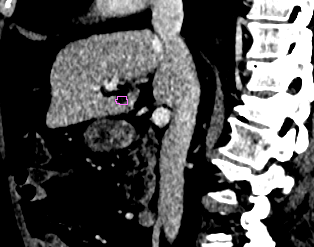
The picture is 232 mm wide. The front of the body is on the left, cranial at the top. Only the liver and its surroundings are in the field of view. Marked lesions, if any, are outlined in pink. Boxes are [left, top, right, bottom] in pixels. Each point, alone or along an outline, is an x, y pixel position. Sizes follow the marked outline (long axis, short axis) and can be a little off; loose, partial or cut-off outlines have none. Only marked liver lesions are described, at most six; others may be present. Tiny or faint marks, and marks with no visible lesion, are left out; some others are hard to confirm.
Liver CT, portal venous phase, sagittal reformat, liver window, W 160 L 100.
There is a hypoattenuating lesion in the left hepatic lobe, subcapsular, measuring about 8 x 6 mm. At this size it is too small to characterize.